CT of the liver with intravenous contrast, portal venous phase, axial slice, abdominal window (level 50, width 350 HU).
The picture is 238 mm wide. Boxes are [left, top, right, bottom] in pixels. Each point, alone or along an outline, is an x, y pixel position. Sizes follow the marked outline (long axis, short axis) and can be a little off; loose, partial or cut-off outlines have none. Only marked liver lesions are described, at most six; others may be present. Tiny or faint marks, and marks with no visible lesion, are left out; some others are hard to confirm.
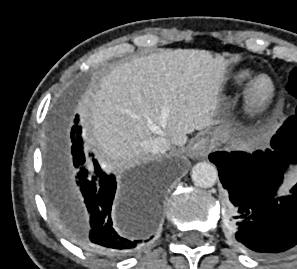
Hypoattenuating lesion in the liver, subcapsular, about 4 mm. It is too small to characterize. Location on the image: [212, 54, 215, 57].